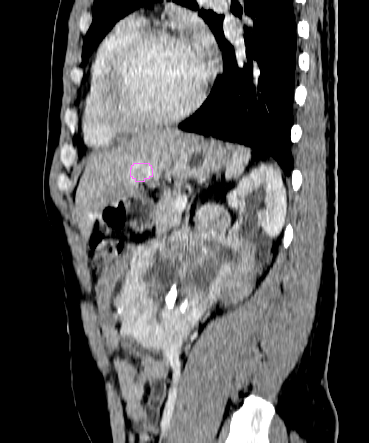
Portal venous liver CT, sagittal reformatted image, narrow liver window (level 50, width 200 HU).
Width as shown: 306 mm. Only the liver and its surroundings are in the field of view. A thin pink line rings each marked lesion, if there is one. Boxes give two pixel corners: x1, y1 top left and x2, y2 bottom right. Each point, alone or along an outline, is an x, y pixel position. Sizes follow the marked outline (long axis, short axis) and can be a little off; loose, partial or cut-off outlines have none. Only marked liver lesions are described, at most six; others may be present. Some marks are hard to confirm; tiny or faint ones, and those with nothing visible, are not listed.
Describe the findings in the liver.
Slightly hyperattenuating lesion in the left liver lobe, about 1.8 x 1.4 cm.
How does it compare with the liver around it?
It measures about 95 HU against about 80 HU in the liver around it.